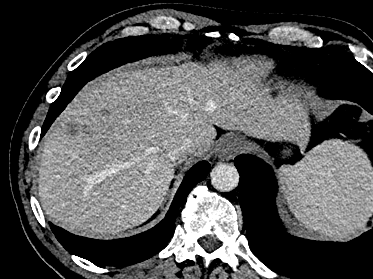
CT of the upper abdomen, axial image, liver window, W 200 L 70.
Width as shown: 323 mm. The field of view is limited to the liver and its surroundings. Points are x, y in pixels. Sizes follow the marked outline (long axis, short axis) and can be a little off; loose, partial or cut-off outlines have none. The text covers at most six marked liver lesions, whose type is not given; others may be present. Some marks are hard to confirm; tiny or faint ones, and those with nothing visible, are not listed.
On this image: Two marked liver lesions are seen on this slice. (1) 1.3 x 1.1 cm hypoattenuating lesion in the right lobe, at (72, 129). (2) 0.8 cm hypoattenuating focal lesion in the left lobe, at (274, 93). Lesion 1's attenuation is about 50 HU; the adjacent liver is about 85 HU.
Summary: Two liver lesions in both lobes, the largest 1.3 cm on this slice.